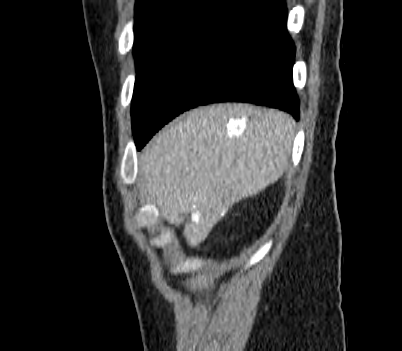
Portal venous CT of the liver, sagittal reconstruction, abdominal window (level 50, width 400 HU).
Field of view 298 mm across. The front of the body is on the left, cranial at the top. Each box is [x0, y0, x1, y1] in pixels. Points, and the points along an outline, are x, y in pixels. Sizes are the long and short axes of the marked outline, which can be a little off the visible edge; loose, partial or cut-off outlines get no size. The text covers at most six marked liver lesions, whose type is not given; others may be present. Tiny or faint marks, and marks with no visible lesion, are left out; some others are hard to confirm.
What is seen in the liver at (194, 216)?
Hyperattenuating lesion in the right hepatic lobe, about 9 x 6 mm.
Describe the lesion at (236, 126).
Rounded markedly hyperattenuating focal lesion in the right liver lobe, about 16 x 15 mm. A markedly hyperattenuating focus of over 300 HU lies within it at (232, 124).